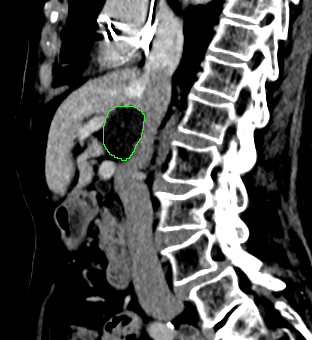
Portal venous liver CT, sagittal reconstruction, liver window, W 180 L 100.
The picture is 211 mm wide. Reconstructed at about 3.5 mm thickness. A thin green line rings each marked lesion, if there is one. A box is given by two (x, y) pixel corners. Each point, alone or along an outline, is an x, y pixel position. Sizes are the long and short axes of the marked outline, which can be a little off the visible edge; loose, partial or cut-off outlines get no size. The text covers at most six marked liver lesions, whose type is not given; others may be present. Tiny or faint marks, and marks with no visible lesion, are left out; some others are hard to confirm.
Ovoid hypoattenuating focal lesion in the liver, about 3.6 x 2.6 cm. It measures about 15 HU against about 100 HU in the liver around it. It is well circumscribed.